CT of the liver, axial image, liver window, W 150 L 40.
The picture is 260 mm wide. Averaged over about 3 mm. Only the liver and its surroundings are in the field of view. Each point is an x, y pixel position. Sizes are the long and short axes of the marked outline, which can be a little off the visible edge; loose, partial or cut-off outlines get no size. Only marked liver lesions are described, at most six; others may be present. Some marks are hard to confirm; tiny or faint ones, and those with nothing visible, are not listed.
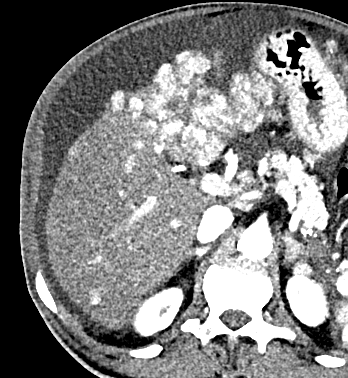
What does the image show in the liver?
This slice shows three marked liver lesions. (1) Large hyperattenuating lesion, mostly in the left hepatic lobe, at (196, 108). (2) 1.0 x 1.0 cm round hyperattenuating focal lesion in the right liver lobe, posteriorly, at (94, 296). (3) Hyperattenuating lesion in the right lobe, at (128, 165).